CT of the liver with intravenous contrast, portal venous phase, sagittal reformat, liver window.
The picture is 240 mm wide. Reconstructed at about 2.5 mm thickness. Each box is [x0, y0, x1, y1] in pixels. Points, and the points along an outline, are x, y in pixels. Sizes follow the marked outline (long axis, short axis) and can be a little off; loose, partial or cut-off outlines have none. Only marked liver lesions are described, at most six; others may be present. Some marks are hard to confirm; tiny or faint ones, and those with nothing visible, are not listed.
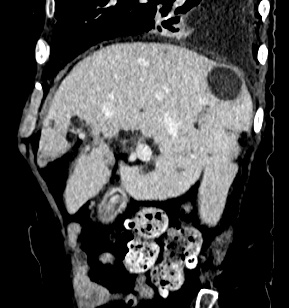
This plane shows at least two marked liver lesions. (1) 31 by 26 mm rounded hypoattenuating lesion in the right hepatic lobe, toward the back, outline 217,66 229,67 230,69 237,73 237,75 240,78 241,87 239,93 235,98 221,99 212,93 208,85 207,77 214,67. (2) Hypoattenuating lesion, in the liver, at (76, 124). This plane passes near its edge. Lesion 1 measures about 25 HU against about 100 HU in the liver around it. It is well circumscribed.